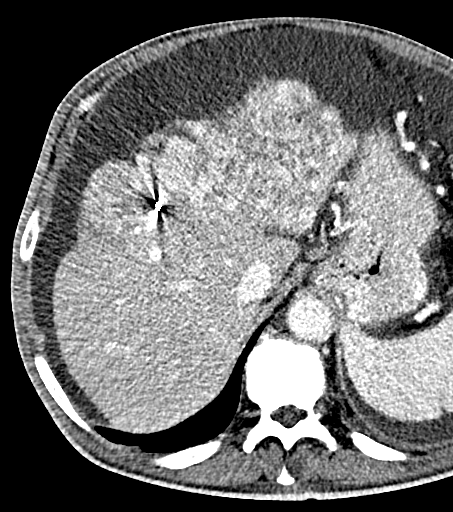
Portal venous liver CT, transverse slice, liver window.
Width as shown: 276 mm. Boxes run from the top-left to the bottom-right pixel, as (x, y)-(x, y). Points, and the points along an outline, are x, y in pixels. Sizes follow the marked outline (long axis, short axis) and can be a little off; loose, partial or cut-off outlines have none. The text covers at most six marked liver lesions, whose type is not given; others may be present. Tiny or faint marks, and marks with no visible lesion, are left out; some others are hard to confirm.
- Findings: Large mass lesion with heterogeneous contrast enhancement mainly in the left lobe.
- Appearance: It ranges from about 45 to 110 HU.
- Position: (272, 148).
- Impression: Large mass lesion with heterogeneous contrast enhancement mainly in the left lobe on this slice.